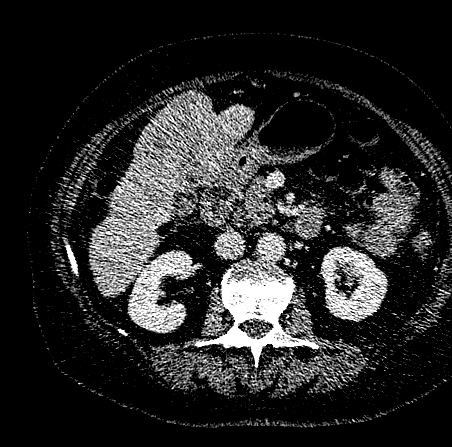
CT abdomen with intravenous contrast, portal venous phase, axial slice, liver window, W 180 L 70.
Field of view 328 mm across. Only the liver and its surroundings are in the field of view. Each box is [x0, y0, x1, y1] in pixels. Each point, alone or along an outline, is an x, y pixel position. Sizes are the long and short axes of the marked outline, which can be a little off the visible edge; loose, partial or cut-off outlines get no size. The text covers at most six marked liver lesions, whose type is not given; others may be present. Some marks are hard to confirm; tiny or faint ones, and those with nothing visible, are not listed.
There is a hypoattenuating lesion in the liver. It is larger on the slices below. Its attenuation is about 30 HU; the adjacent liver is about 80 HU. Position: (193, 180).